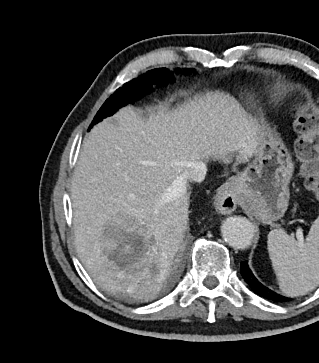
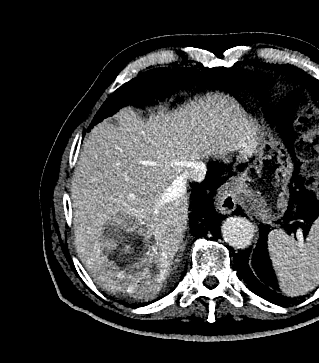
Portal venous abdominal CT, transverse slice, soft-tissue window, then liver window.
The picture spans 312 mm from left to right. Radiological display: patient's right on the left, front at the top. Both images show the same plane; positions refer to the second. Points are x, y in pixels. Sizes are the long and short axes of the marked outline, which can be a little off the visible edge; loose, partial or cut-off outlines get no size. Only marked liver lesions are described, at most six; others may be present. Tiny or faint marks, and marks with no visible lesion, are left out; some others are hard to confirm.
An ovoid hypoattenuating mass is seen in the right liver lobe; it measures about 8.7 x 5.4 cm on this slice. It measures about 70 HU against about 100 HU in the liver around it. It enhances only in part, measuring from about 30 to 100 HU.